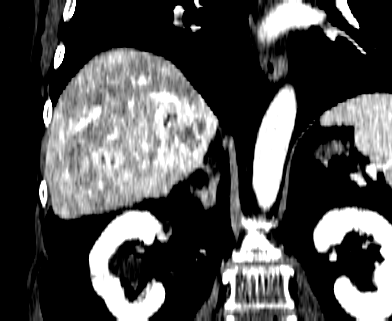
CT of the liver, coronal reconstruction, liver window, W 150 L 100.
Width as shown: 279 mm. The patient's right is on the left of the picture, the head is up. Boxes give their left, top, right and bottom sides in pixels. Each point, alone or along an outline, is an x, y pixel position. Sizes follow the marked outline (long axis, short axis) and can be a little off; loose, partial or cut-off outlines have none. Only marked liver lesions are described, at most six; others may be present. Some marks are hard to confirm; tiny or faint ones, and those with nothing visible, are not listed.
Description: This plane shows at least three marked liver lesions. (1) Hypoattenuating lesion mostly in the right hepatic lobe, at (178, 136). (2) Lobulated hypoattenuating lesion in the right liver lobe, at (95, 130). (3) Hypoattenuating lesion in the right hepatic lobe, at (102, 157). Only its margin lies in this plane.
Conclusion: Multiple liver lesions in the right lobe. All are hypoattenuating to the liver.